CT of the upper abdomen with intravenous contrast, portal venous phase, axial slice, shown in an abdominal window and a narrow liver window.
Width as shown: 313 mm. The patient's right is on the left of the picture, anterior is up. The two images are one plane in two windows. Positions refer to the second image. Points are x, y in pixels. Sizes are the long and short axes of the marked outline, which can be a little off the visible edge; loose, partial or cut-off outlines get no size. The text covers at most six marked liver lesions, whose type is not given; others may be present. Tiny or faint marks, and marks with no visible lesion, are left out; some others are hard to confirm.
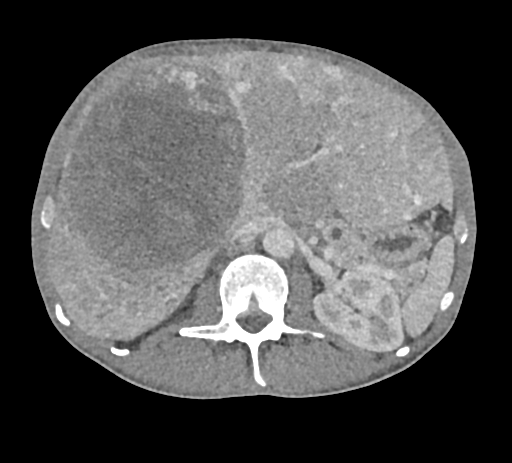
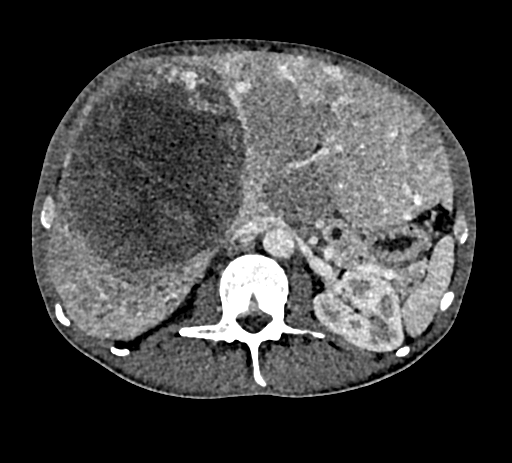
{"findings": "This slice shows three marked areas, which belong to two liver lesions. (1a) 13.7 x 10.8 cm hypoattenuating part in the liver, at (155, 180). (1b) Large hypoattenuating part, mostly in the left hepatic lobe, at (281, 127). (2) Faintly hypoattenuating lesion in the left liver lobe, at (421, 143).", "appearance": "Part 1a measures about 45 HU against about 95 HU in the liver around it. It is partially enhancing, ranging from about 20 to 80 HU.", "impression": "Multiple liver lesions in both lobes. All are hypoattenuating to the liver."}